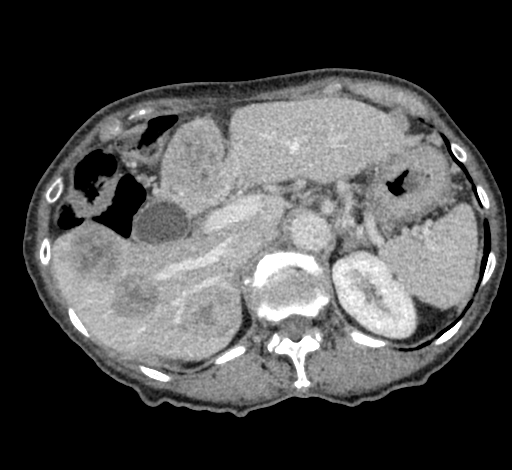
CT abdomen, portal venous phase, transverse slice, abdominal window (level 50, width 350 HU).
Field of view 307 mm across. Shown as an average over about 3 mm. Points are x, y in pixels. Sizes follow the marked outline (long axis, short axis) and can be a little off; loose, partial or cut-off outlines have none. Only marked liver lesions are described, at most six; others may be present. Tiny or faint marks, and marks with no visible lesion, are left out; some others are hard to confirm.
- Findings: This slice shows three marked liver lesions. (1) Hypoattenuating lesion in the right lobe, 66 x 31 mm overall, at (94, 254). (2) Hypoattenuating lesion, 45 x 33 mm, in the liver, at (194, 166). (3) 34 x 31 mm hypoattenuating lesion mainly in the right lobe, at (213, 311).
- Appearance: Lesion 1 measures about 70 HU against about 115 HU in the liver around it. It may consist of adjoining lesions.
- Impression: Three liver lesions, the largest 6.6 cm on this slice. All are hypoattenuating to the liver.